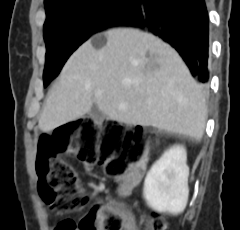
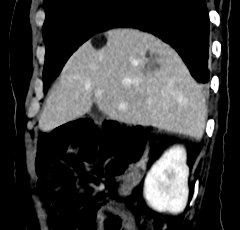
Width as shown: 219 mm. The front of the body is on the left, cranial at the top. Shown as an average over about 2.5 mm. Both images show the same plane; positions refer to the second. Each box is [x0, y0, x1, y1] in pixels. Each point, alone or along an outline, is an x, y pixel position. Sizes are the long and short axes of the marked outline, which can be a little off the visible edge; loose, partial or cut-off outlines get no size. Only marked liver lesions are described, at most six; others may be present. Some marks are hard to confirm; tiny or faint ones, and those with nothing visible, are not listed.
CT of the upper abdomen, portal venous phase, sagittal reformatted image, soft-tissue window, then liver window.
Description: Two marked liver lesions are seen on this plane. (1) 22 x 17 mm hypoattenuating focal lesion in the right lobe, within [142, 50, 159, 72]. (2) 17 x 14 mm rounded hypoattenuating focal lesion in the right liver lobe, within [91, 33, 106, 49]. Lesion 1's attenuation is about 80 HU; the adjacent liver is about 115 HU.
Impression: Two liver lesions in the right lobe, the largest 2.2 cm on this plane.